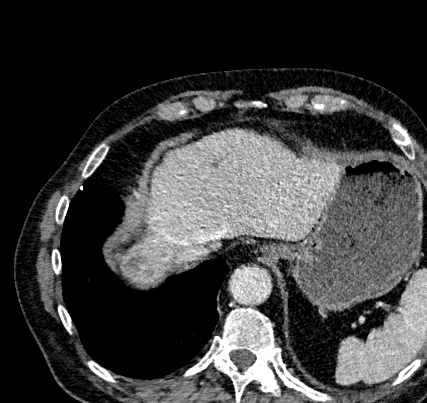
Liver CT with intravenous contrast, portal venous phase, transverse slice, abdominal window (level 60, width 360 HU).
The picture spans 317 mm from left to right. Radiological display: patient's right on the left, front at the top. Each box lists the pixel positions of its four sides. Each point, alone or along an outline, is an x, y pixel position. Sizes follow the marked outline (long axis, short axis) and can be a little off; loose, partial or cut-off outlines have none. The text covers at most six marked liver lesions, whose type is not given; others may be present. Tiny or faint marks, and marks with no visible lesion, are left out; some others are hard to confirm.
{"findings": "Two marked liver lesions are seen on this slice. (1) 2.2 x 1.7 cm hypoattenuating lesion in the liver, within left=126, top=251, right=153, bottom=275. (2) Hypoattenuating focal lesion in the liver, at (214, 164).", "appearance": "Lesion 1's attenuation is about 70 HU; the adjacent liver is about 110 HU.", "impression": "Multiple liver lesions, up to 2.2 cm here."}